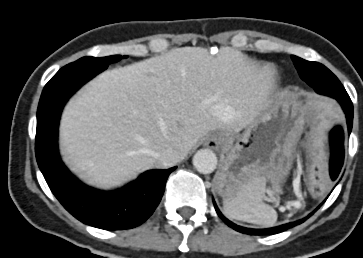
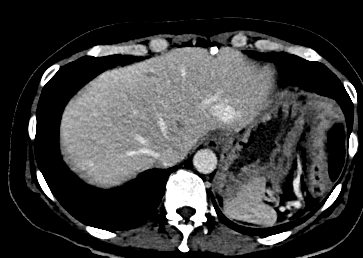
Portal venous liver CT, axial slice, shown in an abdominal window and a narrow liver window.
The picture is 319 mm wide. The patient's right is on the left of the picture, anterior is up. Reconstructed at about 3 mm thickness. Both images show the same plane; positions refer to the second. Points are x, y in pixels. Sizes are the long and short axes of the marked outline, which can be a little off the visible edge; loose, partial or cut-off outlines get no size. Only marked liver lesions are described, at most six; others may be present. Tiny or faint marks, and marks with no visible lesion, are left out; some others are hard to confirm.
FINDINGS: A hyperattenuating focal lesion is seen in the left liver lobe; it measures about 20 x 16 mm on this slice. It measures about 155 HU against about 115 HU in the liver around it.
Summary: Hyperattenuating focal lesion, 2.0 cm, in the left liver lobe.